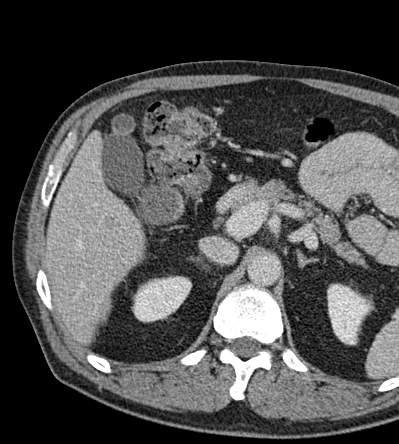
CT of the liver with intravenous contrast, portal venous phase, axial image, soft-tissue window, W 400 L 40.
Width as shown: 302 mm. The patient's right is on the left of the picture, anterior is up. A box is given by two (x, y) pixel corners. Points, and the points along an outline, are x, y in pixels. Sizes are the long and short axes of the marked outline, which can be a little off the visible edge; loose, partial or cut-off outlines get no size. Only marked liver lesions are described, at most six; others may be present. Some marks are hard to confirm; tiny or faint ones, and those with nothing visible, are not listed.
Findings: A round hypoattenuating lesion is seen in the right lobe; it measures about 1.0 x 0.9 cm on this slice. It measures about 75 HU against about 95 HU in the liver around it. Its outline runs through (106, 217) (113, 217) (117, 222) (117, 225) (112, 228) (107, 227) (105, 224).
IMPRESSION: Round hypoattenuating lesion, 1.0 cm, in the right lobe.